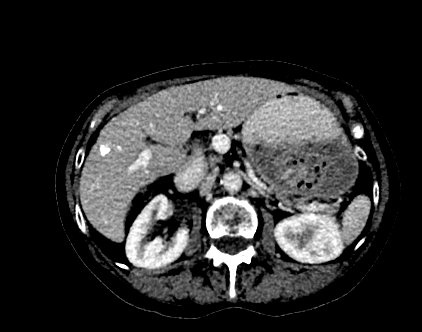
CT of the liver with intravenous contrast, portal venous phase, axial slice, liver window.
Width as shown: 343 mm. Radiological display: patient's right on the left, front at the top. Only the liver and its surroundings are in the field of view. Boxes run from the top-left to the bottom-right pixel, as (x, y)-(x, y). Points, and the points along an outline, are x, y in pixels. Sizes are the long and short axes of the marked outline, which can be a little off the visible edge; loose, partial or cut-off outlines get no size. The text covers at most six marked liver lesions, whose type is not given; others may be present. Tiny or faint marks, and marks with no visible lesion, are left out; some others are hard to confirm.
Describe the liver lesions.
There is a markedly hyperattenuating focal lesion in the right hepatic lobe, measuring about 0.9 cm.
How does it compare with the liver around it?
It contains markedly hyperattenuating material (over 300 HU) at (103, 150).
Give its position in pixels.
Its bounding box is (99, 143)-(109, 153).